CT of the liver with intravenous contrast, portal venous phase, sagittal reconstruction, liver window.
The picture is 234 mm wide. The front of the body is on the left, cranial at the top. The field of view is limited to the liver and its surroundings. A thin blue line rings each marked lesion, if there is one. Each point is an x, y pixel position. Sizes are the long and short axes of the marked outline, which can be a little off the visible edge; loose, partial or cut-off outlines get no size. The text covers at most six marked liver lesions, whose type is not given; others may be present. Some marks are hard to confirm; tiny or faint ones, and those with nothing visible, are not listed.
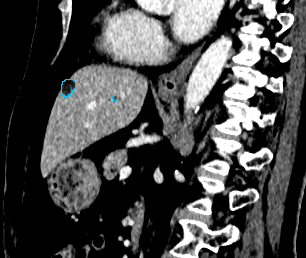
- Findings: This plane shows two marked liver lesions. (1) Oval hypoattenuating focal lesion, 1.3 x 1.0 cm, in the left lobe, at (67, 87). (2) Hypoattenuating focal lesion, 0.4 cm, in the left liver lobe, at (115, 97). At this size, lesion 2 is too small to characterize.
- Appearance: Lesion 1 is hypoattenuating to the liver parenchyma by about 100 HU (10 versus 110 HU). Its margin is well defined.
- Impression: Two liver lesions in the left lobe, the largest 1.3 cm on this plane.